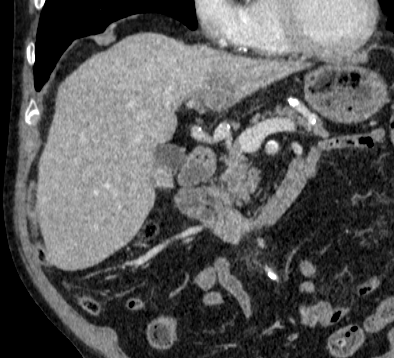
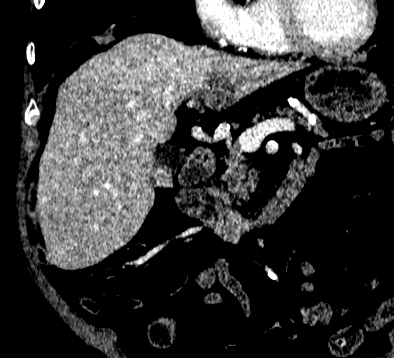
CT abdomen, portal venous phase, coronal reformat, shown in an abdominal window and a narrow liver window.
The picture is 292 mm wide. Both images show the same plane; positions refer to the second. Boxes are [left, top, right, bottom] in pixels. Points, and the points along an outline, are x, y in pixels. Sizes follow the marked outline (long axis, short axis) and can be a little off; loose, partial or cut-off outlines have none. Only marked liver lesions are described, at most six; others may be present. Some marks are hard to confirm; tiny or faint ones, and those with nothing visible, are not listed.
- Findings: This plane shows a hypoattenuating mass in the left hepatic lobe, subcapsular, about 3.1 x 2.9 cm.
- Appearance: Its attenuation is about 65 HU; the adjacent liver is about 110 HU.
- Position: Its edge follows 214,70 228,71 231,76 238,82 235,100 222,108 211,107 199,97 199,93 206,87 207,74 210,71.
- Impression: Hypoattenuating mass, 3.1 cm, in the left hepatic lobe.